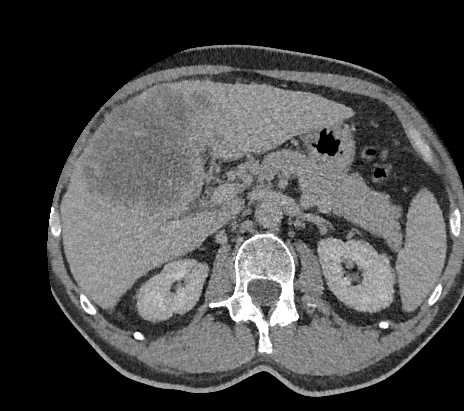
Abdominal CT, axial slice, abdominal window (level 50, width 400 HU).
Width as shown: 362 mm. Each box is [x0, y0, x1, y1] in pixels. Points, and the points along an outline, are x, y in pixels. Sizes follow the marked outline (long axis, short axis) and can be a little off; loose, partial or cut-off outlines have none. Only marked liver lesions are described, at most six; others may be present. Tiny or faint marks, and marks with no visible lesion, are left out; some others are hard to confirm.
Findings: This slice shows two marked areas that join into one lesion outside it. (1a) 119 x 85 mm hypoattenuating part mainly in the right lobe, within [82, 89, 211, 214]. (1b) Hypoattenuating part, 8 x 6 mm, in the liver, within [213, 134, 222, 142]. Part 1a's attenuation is about 40 HU; the adjacent liver is about 75 HU.